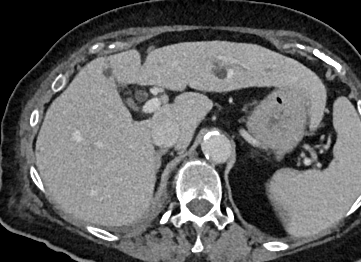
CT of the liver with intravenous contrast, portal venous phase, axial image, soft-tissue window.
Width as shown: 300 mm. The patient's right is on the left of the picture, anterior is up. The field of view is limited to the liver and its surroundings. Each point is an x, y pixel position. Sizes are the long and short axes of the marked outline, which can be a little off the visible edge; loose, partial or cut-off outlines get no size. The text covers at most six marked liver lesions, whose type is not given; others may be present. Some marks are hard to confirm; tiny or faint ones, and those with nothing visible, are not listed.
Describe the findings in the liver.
This slice shows two marked liver lesions. (1) Hypoattenuating focal lesion, 1.4 x 1.4 cm, in the left lobe, at (220, 71). (2) Hypoattenuating lesion, 0.9 cm, in the liver, at (107, 73).
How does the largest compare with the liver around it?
Lesion 1's attenuation is about 15 HU; the adjacent liver is about 90 HU. Its margin is well defined.